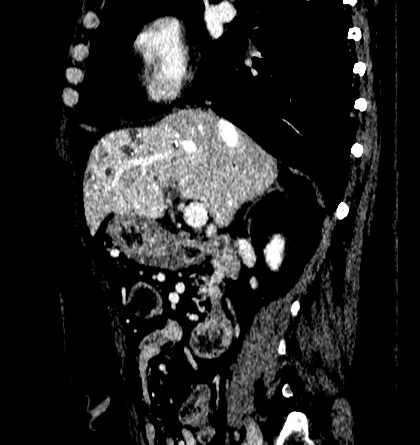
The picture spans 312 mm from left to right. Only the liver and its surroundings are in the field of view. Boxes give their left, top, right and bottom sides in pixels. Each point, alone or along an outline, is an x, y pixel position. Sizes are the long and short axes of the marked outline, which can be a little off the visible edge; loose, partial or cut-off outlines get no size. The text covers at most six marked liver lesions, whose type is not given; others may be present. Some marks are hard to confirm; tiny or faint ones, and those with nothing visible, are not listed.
CT abdomen with intravenous contrast, portal venous phase, sagittal reformat, liver window, W 180 L 90.
On this image: This plane shows three marked liver lesions. (1) Hypoattenuating lesion in the liver, at (135, 136). (2) Hypoattenuating focal lesion, 7 mm, in the liver, outline (125, 146) (131, 148) (131, 151) (129, 153) (126, 153) (124, 151) (123, 148). (3) 6 mm hypoattenuating focal lesion in the left lobe, within left=106, top=168, right=112, bottom=174. At this size, lesion 3 is too small to characterize. Lesion 1's attenuation is about 65 HU; the adjacent liver is about 120 HU. It is well circumscribed.
Summary: Three liver lesions on this plane. All are hypoattenuating to the liver.